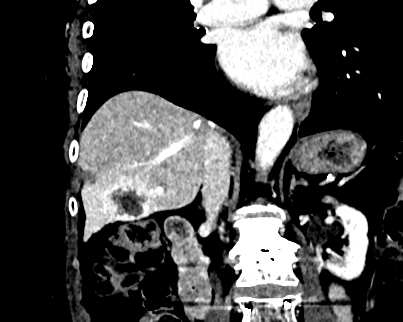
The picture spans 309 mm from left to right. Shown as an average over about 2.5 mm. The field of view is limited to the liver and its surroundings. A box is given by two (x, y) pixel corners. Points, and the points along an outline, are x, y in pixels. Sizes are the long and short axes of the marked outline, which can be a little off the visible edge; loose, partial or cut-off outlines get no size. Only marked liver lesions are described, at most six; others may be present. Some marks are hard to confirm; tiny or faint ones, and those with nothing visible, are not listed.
Portal venous abdominal CT, coronal reformatted image, liver window, W 180 L 100.
FINDINGS: An ovoid hypoattenuating focal lesion is seen in the right liver lobe; it measures about 2.8 x 2.1 cm on this plane. It is hypoattenuating to the liver parenchyma by about 95 HU (65 versus 160 HU). It is partially enhancing, ranging from about 30 to 110 HU. Its outline runs through (117, 189) (134, 190) (142, 198) (142, 211) (140, 214) (129, 215) (119, 213) (117, 208) (110, 200) (110, 194).
Impression: Ovoid hypoattenuating focal lesion in the right liver lobe, up to 2.8 cm here.